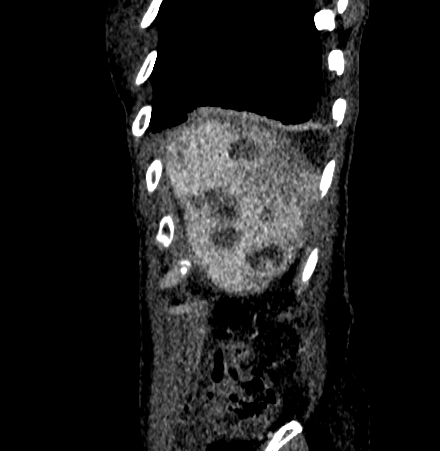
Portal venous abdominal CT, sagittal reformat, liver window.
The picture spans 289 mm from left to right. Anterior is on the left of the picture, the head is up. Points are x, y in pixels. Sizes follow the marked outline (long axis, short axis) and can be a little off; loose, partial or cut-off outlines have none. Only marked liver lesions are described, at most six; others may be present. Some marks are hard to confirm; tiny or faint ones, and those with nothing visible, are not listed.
There are at least five marked areas on this plane; they are parts of at least four liver lesions. (1a) Lobulated hypoattenuating part, in the right hepatic lobe, at (221, 208). Only its margin lies in this plane. (2) 2.4 x 1.8 cm ovoid hypoattenuating lesion in the right liver lobe, at (264, 257). (1b) Rounded poorly enhancing, hypoattenuating part in the right hepatic lobe, at (241, 149). Only its margin lies in this plane. (3) Hypoattenuating focal lesion in the right liver lobe, at (268, 213). Only its margin lies in this plane. (4) Hypoattenuating lesion in the right liver lobe, at (179, 158). Only its margin lies in this plane. Part 1a measures about 65 HU against about 115 HU in the liver around it. It is partially enhancing, ranging from about 35 to 100 HU. It may consist of adjoining lesions.